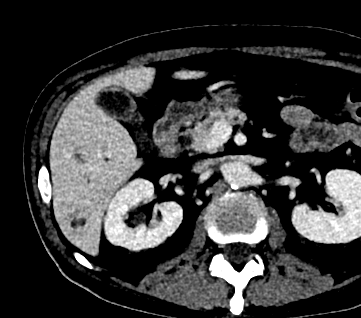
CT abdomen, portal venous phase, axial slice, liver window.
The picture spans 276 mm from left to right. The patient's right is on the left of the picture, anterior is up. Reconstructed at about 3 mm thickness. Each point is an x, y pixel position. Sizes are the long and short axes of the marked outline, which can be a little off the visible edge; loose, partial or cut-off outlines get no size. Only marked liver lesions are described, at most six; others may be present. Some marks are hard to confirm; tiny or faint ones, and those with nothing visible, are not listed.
Description: Poorly enhancing, hypoattenuating lesion in the right hepatic lobe, toward the back. It is hypoattenuating to the liver parenchyma by about 55 HU (45 versus 100 HU). It lies at (77, 223).
IMPRESSION: Poorly enhancing, hypoattenuating lesion in the right hepatic lobe.